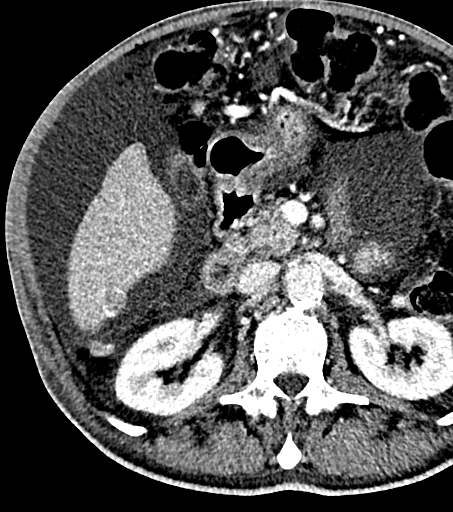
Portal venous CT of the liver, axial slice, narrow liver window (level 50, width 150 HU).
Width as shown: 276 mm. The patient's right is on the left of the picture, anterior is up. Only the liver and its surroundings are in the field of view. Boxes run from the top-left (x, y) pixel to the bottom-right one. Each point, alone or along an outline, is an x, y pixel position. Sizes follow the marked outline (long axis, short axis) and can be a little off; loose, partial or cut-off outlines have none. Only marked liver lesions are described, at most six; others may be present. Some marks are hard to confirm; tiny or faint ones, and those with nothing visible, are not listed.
This slice shows a mildly hypoattenuating lesion in the right hepatic lobe. It measures about 70 HU against about 80 HU in the liver around it. Position: (112, 300).